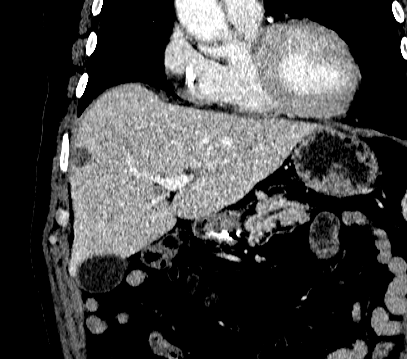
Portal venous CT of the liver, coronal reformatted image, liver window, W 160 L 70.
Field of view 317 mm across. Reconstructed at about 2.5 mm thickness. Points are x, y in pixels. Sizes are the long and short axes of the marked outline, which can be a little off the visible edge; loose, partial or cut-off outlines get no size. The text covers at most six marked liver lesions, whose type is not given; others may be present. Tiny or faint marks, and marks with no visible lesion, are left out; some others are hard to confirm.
FINDINGS: This plane shows a poorly enhancing, hypoattenuating focal lesion in the right lobe, about 17 x 16 mm. It measures about 45 HU against about 90 HU in the liver around it.
Summary: Poorly enhancing, hypoattenuating focal lesion, 1.7 cm, in the right lobe.